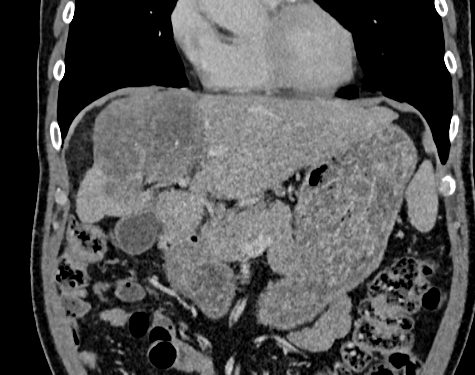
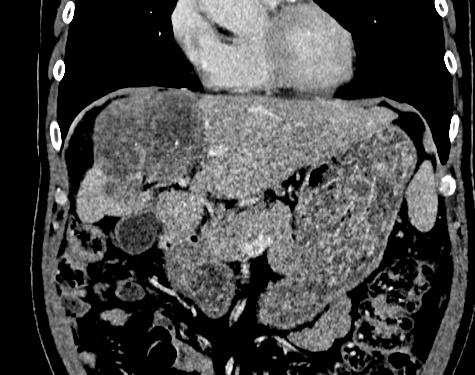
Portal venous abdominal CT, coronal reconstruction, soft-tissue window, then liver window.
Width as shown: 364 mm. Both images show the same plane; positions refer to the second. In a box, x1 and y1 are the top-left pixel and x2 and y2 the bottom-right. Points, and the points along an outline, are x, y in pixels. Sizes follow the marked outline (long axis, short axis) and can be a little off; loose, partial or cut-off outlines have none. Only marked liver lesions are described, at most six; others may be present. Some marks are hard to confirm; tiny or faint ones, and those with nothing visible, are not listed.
{"findings": "Poorly enhancing, hypoattenuating lesion mostly in the right hepatic lobe, about 10.1 x 7.2 cm.", "appearance": "Its attenuation is about 45 HU; the adjacent liver is about 85 HU.", "position": "It lies within x1=95 y1=91 x2=203 y2=199.", "impression": "Poorly enhancing, hypoattenuating lesion mostly in the right hepatic lobe, up to 10.1 cm here."}